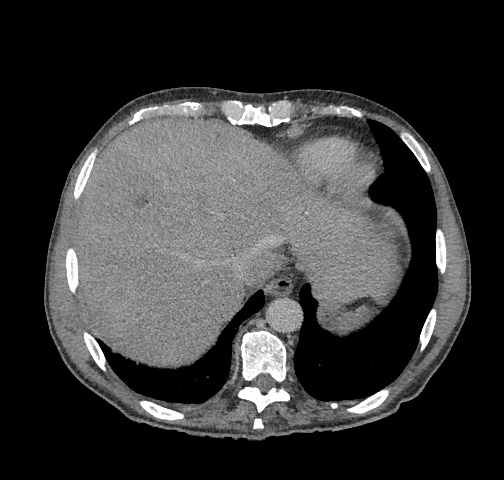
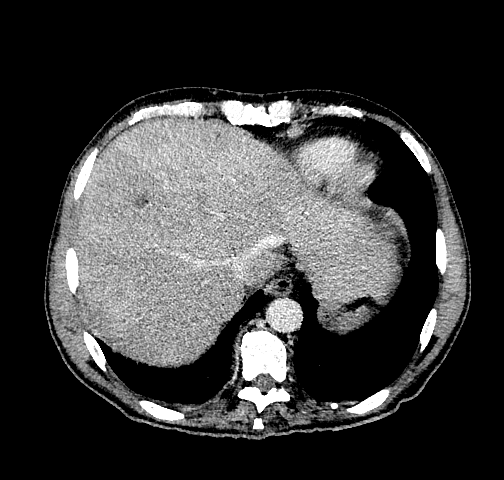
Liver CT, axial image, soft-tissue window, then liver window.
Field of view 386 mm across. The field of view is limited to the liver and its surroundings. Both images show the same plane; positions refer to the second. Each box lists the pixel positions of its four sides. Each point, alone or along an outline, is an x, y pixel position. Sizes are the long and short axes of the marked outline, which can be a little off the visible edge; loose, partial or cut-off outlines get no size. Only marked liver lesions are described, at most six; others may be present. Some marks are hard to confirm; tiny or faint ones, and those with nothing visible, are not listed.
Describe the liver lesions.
Hypoattenuating lesion in the right lobe, about 13 x 11 mm.
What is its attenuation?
It is hypoattenuating to the liver parenchyma by about 30 HU (35 versus 65 HU).
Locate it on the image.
It lies within left=134, top=192, right=148, bottom=207.